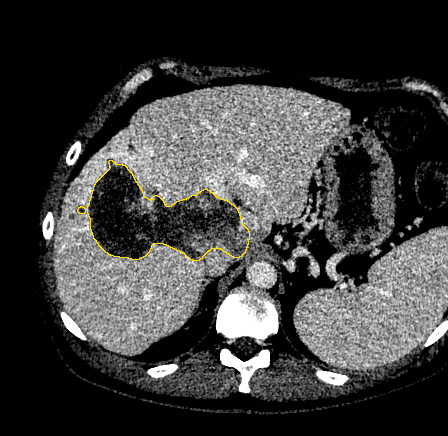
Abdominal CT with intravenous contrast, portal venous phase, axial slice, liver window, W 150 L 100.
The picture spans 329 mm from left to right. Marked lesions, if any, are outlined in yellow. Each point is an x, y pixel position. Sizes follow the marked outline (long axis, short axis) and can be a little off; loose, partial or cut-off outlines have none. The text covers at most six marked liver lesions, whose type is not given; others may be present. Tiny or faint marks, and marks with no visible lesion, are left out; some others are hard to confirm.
Description: One marked liver lesion appears as two separate parts on this slice. (1a) Hypoattenuating part, 120 by 58 mm overall, in the liver, at (124, 223). (1b) 5 mm hypoattenuating part in the right hepatic lobe, at (81, 210). Part 1a measures about 45 HU against about 115 HU in the liver around it. It is partially enhancing. It may consist of adjoining lesions. Its margin is well defined.